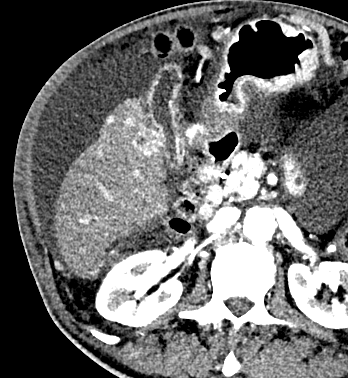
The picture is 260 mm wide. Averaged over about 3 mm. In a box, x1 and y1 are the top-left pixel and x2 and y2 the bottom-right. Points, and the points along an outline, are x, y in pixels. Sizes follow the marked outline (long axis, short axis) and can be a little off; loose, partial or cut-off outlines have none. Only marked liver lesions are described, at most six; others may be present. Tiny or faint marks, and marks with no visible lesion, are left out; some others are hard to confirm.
CT of the upper abdomen, axial image, liver window, W 150 L 40.
{"findings": "This slice shows two marked liver lesions. (1) Hyperattenuating mass lesion, in the liver, at (147, 138). This slice passes near its lower end. (2) 10 x 9 mm rounded hyperattenuating focal lesion in the right lobe, anteriorly, outline 108,115 114,115 117,118 117,122 115,125 109,126 106,123 106,117.", "appearance": "Lesion 1 is hyperattenuating to the liver parenchyma by about 20 HU (70 versus 50 HU). It is heterogeneous, ranging from about 40 to 105 HU.", "impression": "Multiple liver lesions."}